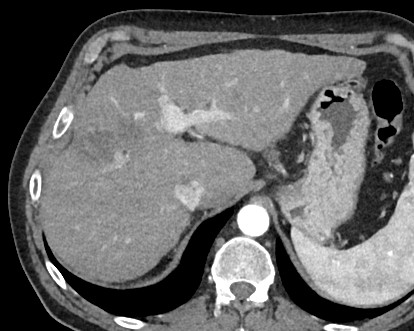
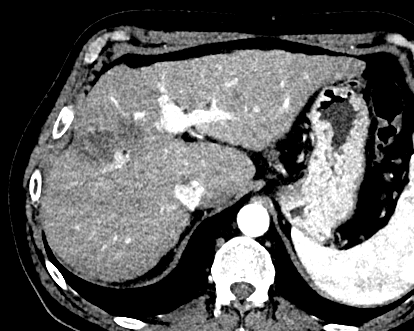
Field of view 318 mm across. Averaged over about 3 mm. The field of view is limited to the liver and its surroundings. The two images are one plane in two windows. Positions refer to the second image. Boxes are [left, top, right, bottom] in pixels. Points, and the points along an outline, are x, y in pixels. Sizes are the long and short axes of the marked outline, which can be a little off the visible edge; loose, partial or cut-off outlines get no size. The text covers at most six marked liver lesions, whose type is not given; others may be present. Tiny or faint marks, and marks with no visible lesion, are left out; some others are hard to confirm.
CT of the upper abdomen, transverse slice, shown in an abdominal window and a narrow liver window.
{"findings": "This slice shows two marked areas that join into one lesion outside it. (1a) 3.3 x 2.5 cm hypoattenuating part in the right liver lobe, outline 95,129 111,132 115,138 112,154 109,159 96,161 88,160 79,155 73,146 74,140 77,136 86,132 93,131. (1b) Slightly hypoattenuating part in the right lobe, at (128, 127).", "appearance": "Part 1a is hypoattenuating to the liver parenchyma by about 25 HU (35 versus 60 HU)."}